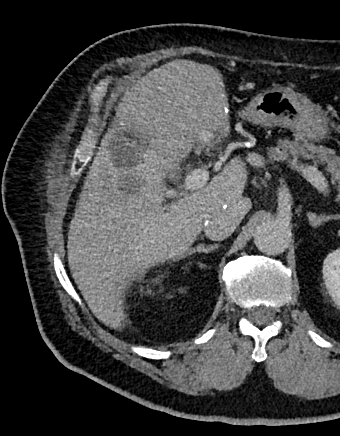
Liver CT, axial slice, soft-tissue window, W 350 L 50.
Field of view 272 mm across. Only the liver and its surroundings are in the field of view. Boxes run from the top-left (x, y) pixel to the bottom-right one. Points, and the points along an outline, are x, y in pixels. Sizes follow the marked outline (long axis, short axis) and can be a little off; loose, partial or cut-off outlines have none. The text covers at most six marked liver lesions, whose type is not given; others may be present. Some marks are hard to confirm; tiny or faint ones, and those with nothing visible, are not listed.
Findings: A lobulated hypoattenuating lesion is seen in the right liver lobe. This slice passes near its lower end. Its attenuation is about 25 HU; the adjacent liver is about 65 HU. Its outline is notched, as when neighboring lesions touch. Position: (126, 145).
Conclusion: Lobulated hypoattenuating lesion in the right liver lobe on this slice.